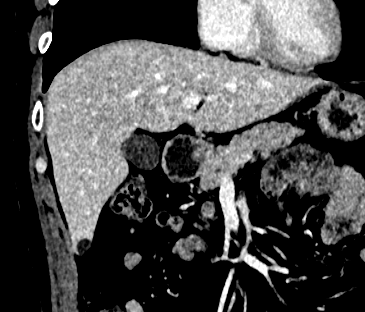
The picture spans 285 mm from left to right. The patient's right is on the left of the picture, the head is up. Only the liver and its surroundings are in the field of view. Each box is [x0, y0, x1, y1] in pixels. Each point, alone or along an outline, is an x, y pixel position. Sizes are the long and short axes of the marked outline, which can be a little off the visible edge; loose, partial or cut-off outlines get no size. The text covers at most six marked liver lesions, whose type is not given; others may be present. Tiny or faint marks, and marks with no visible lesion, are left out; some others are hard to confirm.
Portal venous liver CT, coronal reformat, liver window, W 150 L 80.
- Findings: This plane shows a hypoattenuating lesion in the right lobe, about 12 by 10 mm.
- Appearance: It measures about 15 HU against about 110 HU in the liver around it.
- Position: Its edge follows 83,238 88,239 90,242 90,246 87,250 80,252 77,249 77,243 80,239.
- Impression: Hypoattenuating lesion in the right lobe, up to 1.2 cm here.